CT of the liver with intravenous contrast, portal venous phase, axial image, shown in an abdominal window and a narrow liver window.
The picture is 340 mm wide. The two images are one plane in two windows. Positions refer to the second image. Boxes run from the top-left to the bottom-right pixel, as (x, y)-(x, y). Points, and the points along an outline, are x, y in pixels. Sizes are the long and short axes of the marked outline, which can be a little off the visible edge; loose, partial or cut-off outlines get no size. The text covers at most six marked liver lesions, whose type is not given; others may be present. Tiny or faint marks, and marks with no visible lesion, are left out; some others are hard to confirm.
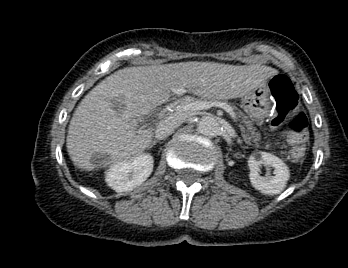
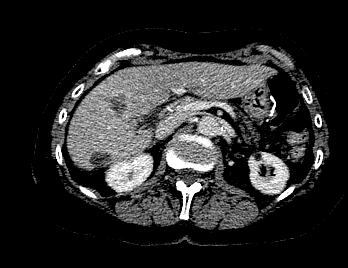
This slice shows two marked liver lesions. (1) Oval hypoattenuating, poorly enhancing lesion, 23 by 17 mm, in the right liver lobe, abutting the liver capsule, within (89, 152)-(112, 168). (2) Rounded hypoattenuating, poorly enhancing lesion in the right lobe, at (117, 104). It is larger on the slices above. Lesion 1 is hypoattenuating to the liver parenchyma by about 55 HU (40 versus 95 HU).